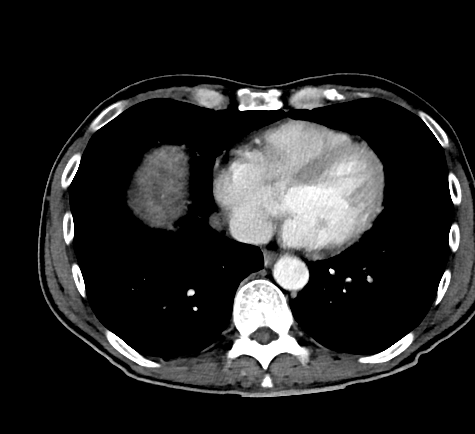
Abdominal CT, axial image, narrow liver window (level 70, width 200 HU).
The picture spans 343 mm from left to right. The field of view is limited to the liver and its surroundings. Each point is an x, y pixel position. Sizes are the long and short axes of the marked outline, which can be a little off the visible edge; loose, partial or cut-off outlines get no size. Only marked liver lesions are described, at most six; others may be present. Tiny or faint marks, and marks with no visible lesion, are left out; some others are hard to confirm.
- Findings: Hypoattenuating lesion in the liver. It is larger on the slices below.
- Appearance: It is hypoattenuating to the liver parenchyma by about 55 HU (45 versus 100 HU).
- Position: It lies at (161, 171).
- Impression: Hypoattenuating lesion in the liver on this slice.